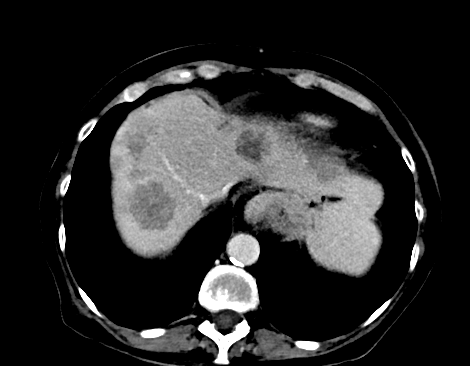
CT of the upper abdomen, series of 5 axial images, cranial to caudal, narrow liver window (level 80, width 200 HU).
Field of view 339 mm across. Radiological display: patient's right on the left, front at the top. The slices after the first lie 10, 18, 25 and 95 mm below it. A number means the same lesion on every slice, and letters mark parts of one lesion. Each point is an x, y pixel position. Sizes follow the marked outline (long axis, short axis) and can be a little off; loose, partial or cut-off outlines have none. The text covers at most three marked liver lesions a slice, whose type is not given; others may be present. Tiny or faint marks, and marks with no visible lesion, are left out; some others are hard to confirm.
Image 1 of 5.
This slice shows six marked areas, which belong to five liver lesions. (1a) Rounded hypoattenuating part, 3.7 x 3.2 cm, in the liver, at (151, 206). (2) Hypoattenuating mass, in the left lobe, at (328, 163). (3) Hypoattenuating focal lesion, in the left hepatic lobe, at (253, 145). This slice passes near its upper end. Part 1a measures about 80 HU against about 110 HU in the liver around it.
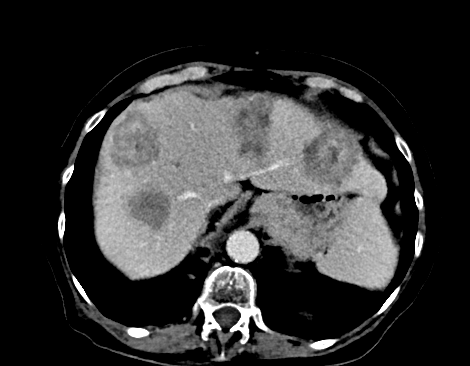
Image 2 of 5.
Four focal liver lesions are marked on this slice. (2) Hypoattenuating mass lesion, 4.5 x 3.9 cm, in the left hepatic lobe, at (329, 159). (4) 4.2 x 3.8 cm hypoattenuating mass in the liver, at (134, 145). (3) Hypoattenuating mass, 5.2 x 3.1 cm, in the left liver lobe, at (251, 117). Lesion 2 measures about 75 HU against about 105 HU in the liver around it.
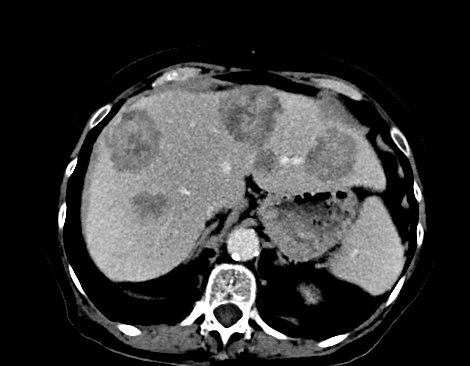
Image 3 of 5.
This slice shows five marked areas, which belong to four liver lesions. (3) Lobulated hypoattenuating mass, 6.5 x 4.4 cm overall, in the left hepatic lobe, at (249, 114). (4) 4.7 x 4.0 cm rounded hypoattenuating lesion in the liver, at (133, 142). (2a) 4.3 x 3.6 cm hypoattenuating part in the left liver lobe, at (332, 159). Lesion 3 measures about 70 HU against about 100 HU in the liver around it. Its outline is notched, as when neighboring lesions touch.
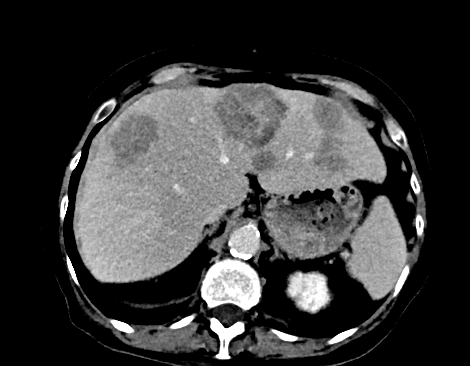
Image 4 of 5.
Three marked liver lesions are seen on this slice. (3) Lobulated hypoattenuating lesion in the left lobe, abutting the liver capsule, 6.6 x 4.8 cm overall, at (251, 114). (4) Hypoattenuating mass, 4.3 x 3.1 cm, in the liver, at (131, 141). (2) Lobulated hypoattenuating lesion, 5.6 x 2.3 cm overall, in the left hepatic lobe, at (330, 157). Lesion 3's attenuation is about 75 HU; the adjacent liver is about 105 HU. It may consist of adjoining lesions.
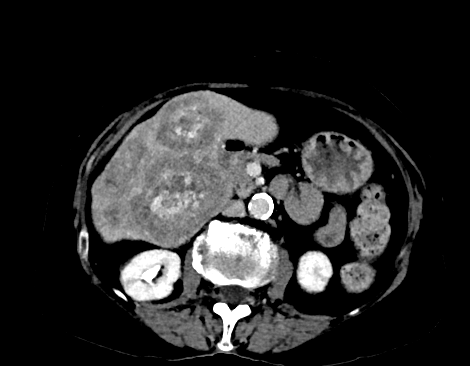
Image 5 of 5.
(5) Faintly hypoattenuating lesion in the liver, about 11.6 x 8.3 cm overall. Its attenuation is about 80 HU; the adjacent liver is about 95 HU. Its attenuation is heterogeneous, from about 65 to 115 HU.
Conclusion: Six marked liver lesions are seen on these slices in both lobes. The largest spans 98 mm transverse, 112 mm anteroposterior and 108 mm craniocaudal, volume about 400 mL.